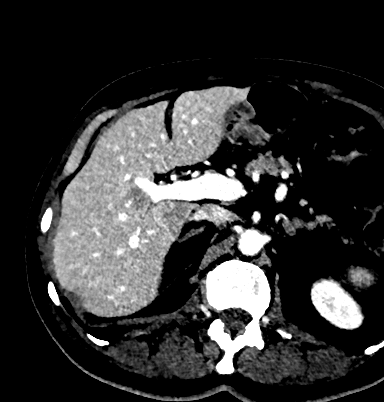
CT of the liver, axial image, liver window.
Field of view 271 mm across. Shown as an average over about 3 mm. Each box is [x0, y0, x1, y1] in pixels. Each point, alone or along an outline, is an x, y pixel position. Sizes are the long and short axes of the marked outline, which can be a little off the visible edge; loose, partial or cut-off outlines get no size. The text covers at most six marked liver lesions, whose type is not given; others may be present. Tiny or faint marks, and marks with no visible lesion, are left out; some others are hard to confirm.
Description: This slice shows two marked liver lesions. (1) 19 x 17 mm hypoattenuating focal lesion in the liver, within [164, 203, 186, 228]. (2) 16 x 14 mm hypoattenuating focal lesion in the right lobe, within [126, 187, 148, 207]. Lesion 1's attenuation is about 95 HU; the adjacent liver is about 115 HU.
Summary: Two liver lesions, the largest 1.9 cm on this slice.